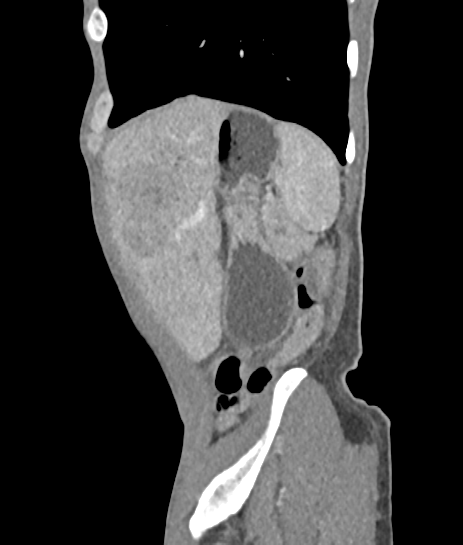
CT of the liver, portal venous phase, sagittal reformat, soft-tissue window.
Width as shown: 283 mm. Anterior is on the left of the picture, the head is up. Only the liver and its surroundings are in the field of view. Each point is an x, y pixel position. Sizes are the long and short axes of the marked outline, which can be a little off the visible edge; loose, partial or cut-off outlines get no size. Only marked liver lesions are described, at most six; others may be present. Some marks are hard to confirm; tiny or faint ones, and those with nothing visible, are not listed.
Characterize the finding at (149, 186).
Hypoattenuating lesion in the left hepatic lobe, about 6.0 x 3.6 cm overall. It is hypoattenuating to the liver parenchyma by about 20 HU (90 versus 110 HU). Its outline is notched, as when neighboring lesions touch.
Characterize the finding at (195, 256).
Hypoattenuating lesion in the left hepatic lobe, about 0.5 cm. At this size it is too small to characterize.